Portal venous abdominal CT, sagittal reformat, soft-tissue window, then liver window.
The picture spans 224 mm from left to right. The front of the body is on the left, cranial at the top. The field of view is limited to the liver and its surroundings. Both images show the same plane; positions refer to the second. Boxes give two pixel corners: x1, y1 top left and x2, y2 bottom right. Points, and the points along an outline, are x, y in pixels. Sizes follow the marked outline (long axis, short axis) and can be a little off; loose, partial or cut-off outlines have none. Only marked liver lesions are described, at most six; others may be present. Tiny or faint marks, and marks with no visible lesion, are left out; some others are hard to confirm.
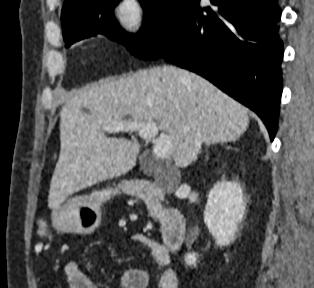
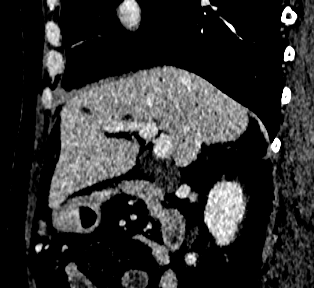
Findings: A hypoattenuating focal lesion is seen in the liver; it measures about 0.8 x 0.6 cm on this plane. Its outline runs through 82,106 85,106 89,109 89,114 83,114 81,111.
Impression: Hypoattenuating focal lesion in the liver, up to 8 mm here.